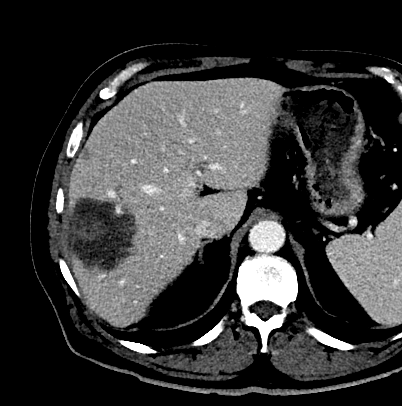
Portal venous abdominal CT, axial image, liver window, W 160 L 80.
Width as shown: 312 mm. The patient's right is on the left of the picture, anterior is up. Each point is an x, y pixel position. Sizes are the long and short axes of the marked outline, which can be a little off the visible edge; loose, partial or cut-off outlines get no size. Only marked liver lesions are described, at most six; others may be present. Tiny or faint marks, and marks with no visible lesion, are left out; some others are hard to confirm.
On this image: This slice shows a round hypoattenuating mass in the right lobe, about 60 by 57 mm. It measures about 30 HU against about 90 HU in the liver around it.
Conclusion: Round hypoattenuating mass, 6.0 cm, in the right lobe.